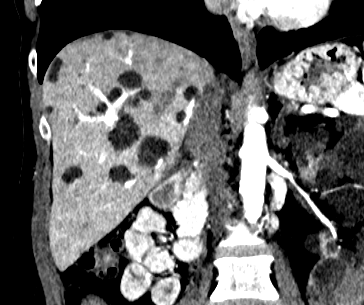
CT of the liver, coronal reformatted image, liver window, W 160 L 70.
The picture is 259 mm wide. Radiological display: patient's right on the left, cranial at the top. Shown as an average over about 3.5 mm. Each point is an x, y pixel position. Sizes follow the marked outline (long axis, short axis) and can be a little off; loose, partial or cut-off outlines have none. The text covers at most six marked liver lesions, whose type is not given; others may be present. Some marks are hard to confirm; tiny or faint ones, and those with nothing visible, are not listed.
Findings: There are at least eight marked areas on this plane; they are parts of at least seven liver lesions. (1a) Large hypoattenuating part, in the right liver lobe, at (151, 149). (2) 16 by 14 mm hypoattenuating lesion in the right lobe, at (120, 174). (3) 15 by 12 mm hypoattenuating focal lesion in the right lobe, at (72, 173). (4) 18 by 9 mm hypoattenuating focal lesion in the right lobe, at (53, 73). (5) Hypoattenuating lesion, 8 mm, in the liver, at (180, 117). (6) 8 by 6 mm hypoattenuating focal lesion in the liver, at (190, 90). At this size, lesions 5 and 6 are too small to characterize. Part 1a is hypoattenuating to the liver parenchyma by about 75 HU (20 versus 95 HU). Its attenuation is heterogeneous, from about 5 to 90 HU. Its outline is notched, as when neighboring lesions touch. It is well circumscribed.
IMPRESSION: Multiple liver lesions. All are hypoattenuating to the liver.